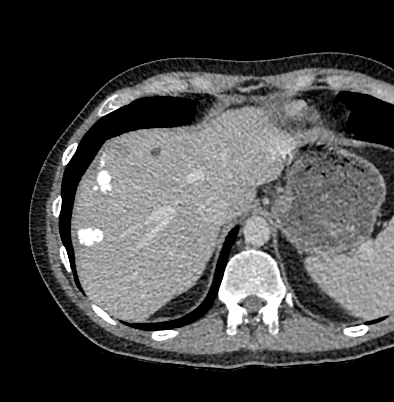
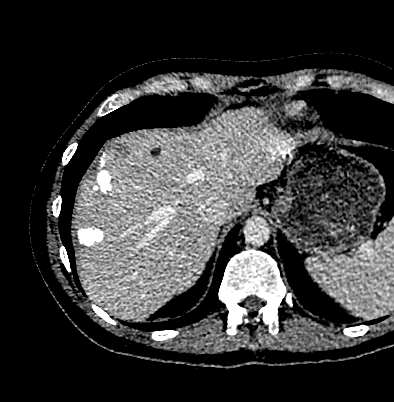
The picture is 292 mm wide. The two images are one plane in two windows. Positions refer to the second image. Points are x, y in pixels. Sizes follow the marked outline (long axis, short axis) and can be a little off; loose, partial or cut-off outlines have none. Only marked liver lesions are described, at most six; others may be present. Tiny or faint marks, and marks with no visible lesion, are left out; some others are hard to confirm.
Abdominal CT, portal venous phase, transverse slice, soft-tissue window, then liver window.
This slice shows four marked liver lesions. (1) Oval markedly hyperattenuating focal lesion, 1.9 x 1.4 cm, in the right lobe, at (88, 235). (2) Markedly hyperattenuating lesion, 1.6 x 1.0 cm, in the right lobe, at (104, 181). (3) Hypoattenuating lesion, in the right liver lobe, anteriorly, at (123, 149). (4) 0.8 x 0.6 cm hypoattenuating lesion in the liver, at (155, 152). At this size, lesion 4 is too small to characterize. Lesion 1 contains markedly hyperattenuating material (over 300 HU).